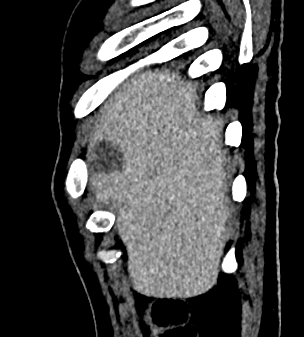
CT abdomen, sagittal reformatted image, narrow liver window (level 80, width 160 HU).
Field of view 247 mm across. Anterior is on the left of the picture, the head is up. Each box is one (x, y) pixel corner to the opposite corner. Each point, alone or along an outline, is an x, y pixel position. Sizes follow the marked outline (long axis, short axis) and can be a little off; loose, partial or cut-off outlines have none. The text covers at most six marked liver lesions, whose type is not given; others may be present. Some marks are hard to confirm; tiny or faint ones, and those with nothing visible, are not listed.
Description: Hypoattenuating lesion in the right liver lobe, about 3.0 x 2.5 cm. It measures about 50 HU against about 90 HU in the liver around it. Its bounding box is (94, 139) to (123, 173).
IMPRESSION: Hypoattenuating lesion, 3.0 cm, in the right liver lobe.